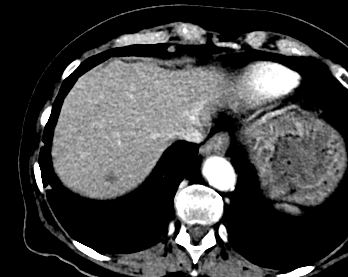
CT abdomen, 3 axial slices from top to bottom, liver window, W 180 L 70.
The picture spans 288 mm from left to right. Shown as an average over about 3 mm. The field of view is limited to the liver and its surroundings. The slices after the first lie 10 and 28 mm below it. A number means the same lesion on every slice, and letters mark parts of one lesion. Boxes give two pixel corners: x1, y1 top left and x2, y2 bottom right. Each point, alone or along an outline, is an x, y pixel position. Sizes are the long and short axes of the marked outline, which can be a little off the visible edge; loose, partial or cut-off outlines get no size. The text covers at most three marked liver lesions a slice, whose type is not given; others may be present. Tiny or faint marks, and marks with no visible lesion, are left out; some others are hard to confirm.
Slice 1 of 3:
(1) There is a round hypoattenuating lesion in the right lobe, measuring about 11 x 10 mm. Its attenuation is about 55 HU; the adjacent liver is about 85 HU. It lies within x1=104 y1=171 x2=117 y2=182.
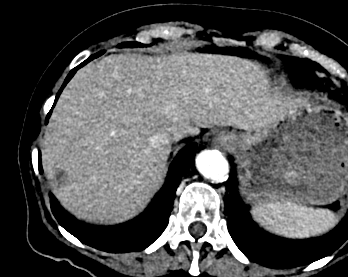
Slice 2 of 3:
(2) A hypoattenuating lesion is seen in the right hepatic lobe. It is hypoattenuating to the liver parenchyma by about 25 HU (60 versus 85 HU). Position: (60, 178).
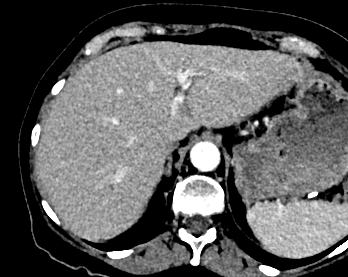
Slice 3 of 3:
No liver lesion is outlined on this slice.
Summary: Two liver lesions are marked in the scan in the right lobe.